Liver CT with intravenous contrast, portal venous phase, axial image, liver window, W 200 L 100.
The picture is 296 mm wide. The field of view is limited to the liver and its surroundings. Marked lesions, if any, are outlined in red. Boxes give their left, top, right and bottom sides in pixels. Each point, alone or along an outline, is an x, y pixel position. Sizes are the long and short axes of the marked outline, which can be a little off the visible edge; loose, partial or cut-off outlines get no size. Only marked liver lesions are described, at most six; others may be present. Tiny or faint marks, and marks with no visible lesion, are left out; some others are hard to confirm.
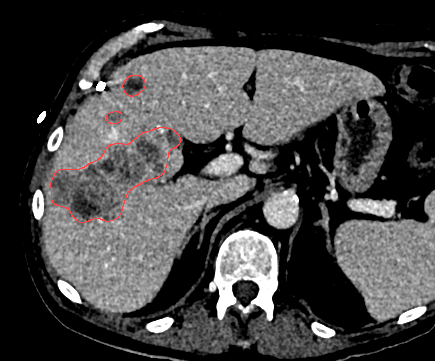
On this image: Three focal liver lesions are marked on this slice. (1) Hypoattenuating mass lesion, 9.6 x 4.1 cm overall, mostly in the right hepatic lobe, at (97, 191). (2) Rounded poorly enhancing, hypoattenuating lesion, 1.5 x 1.3 cm, in the liver, at (133, 85). (3) Hypoattenuating lesion, 1.0 x 0.7 cm, in the right hepatic lobe, anteriorly, at (115, 117). Lesion 1 is hypoattenuating to the liver parenchyma by about 35 HU (75 versus 110 HU). It enhances unevenly, from about 40 to 110 HU. It may consist of adjoining lesions.
Conclusion: Multiple liver lesions, up to 9.6 cm here. All are hypoattenuating to the liver.